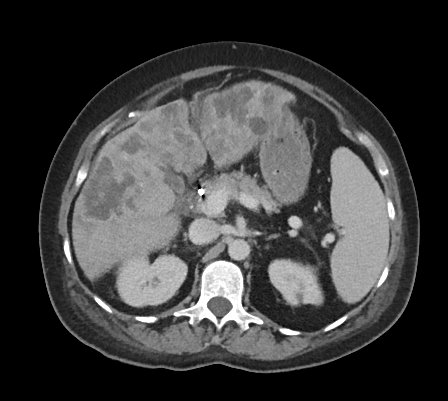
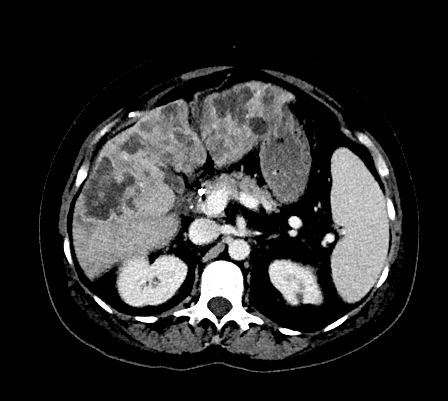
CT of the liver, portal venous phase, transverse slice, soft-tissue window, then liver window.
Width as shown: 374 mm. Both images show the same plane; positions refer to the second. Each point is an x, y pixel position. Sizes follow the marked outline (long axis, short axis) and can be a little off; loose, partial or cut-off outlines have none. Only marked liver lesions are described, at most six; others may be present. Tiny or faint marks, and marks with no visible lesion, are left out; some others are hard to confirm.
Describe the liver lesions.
There are at least five marked areas on this slice; they are parts of at least three liver lesions. (1a) Large hypoattenuating part in the left liver lobe, at (261, 114). (2) 5.4 x 5.0 cm hypoattenuating mass in the right lobe, at (107, 194). (1b) Lobulated faintly hypoattenuating part mostly in the left hepatic lobe, at (180, 148). (1c) Oval hypoattenuating part, 2.2 x 1.6 cm, in the liver, at (134, 143). (3) Hypoattenuating lesion, in the right lobe, at (83, 223).
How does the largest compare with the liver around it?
Part 1a is hypoattenuating to the liver parenchyma by about 20 HU (45 versus 65 HU). It enhances only in part, measuring from about 15 to 80 HU. Its outline is notched, as when neighboring lesions touch.